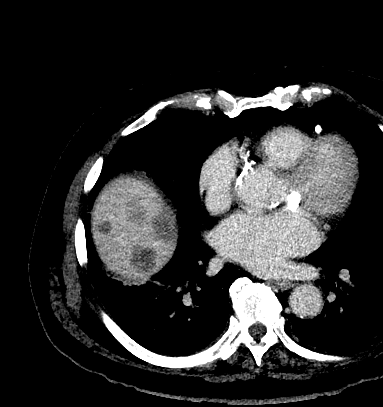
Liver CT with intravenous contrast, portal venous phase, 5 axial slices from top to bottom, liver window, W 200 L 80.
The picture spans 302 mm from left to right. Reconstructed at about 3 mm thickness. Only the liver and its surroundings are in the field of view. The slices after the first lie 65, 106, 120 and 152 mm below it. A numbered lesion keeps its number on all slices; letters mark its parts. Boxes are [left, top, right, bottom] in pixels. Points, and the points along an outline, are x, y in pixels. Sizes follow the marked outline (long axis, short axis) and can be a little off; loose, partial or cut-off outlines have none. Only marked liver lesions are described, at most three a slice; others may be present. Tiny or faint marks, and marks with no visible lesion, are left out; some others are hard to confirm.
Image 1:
This slice shows four marked areas, which belong to two liver lesions. (1a) Hypoattenuating, poorly enhancing part in the right hepatic lobe, at (164, 225). It is larger on the slices below. (2) Round poorly enhancing, hypoattenuating lesion, 22 x 21 mm, in the right liver lobe, toward the back, within [130, 246, 155, 272]. (1b) Oval hypoattenuating part in the right lobe, at (136, 212). This slice passes near its upper end. Part 1a is hypoattenuating to the liver parenchyma by about 45 HU (55 versus 100 HU).
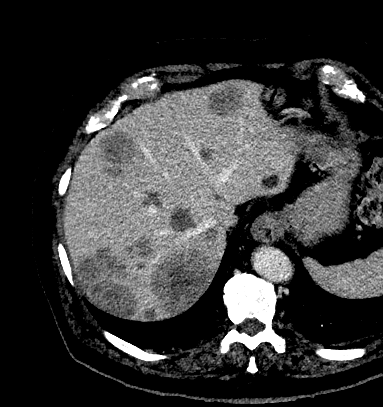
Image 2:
This slice shows ten marked areas, which belong to seven liver lesions. (3a) Oval hypoattenuating, poorly enhancing part, 59 x 42 mm, mainly in the right lobe, subcapsular, within [150, 248, 215, 313]. (3b) 60 x 40 mm hypoattenuating, poorly enhancing part in the right hepatic lobe, posteriorly, abutting the liver capsule, within [77, 247, 139, 317]. (4) 38 x 31 mm hypoattenuating mass lesion in the right lobe, toward the front, within [98, 130, 137, 177]. Part 3a's attenuation is about 55 HU; the adjacent liver is about 95 HU.
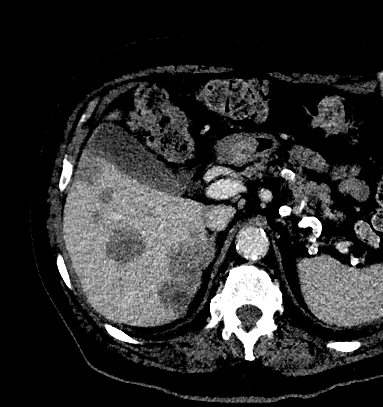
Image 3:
There are five marked areas on this slice; they are parts of four liver lesions. (3a) 66 x 33 mm hypoattenuating, poorly enhancing part mainly in the right lobe, subcapsular, within [158, 232, 212, 313]. (3b) Rounded hypoattenuating, poorly enhancing part, 34 x 32 mm, in the right hepatic lobe, within [105, 222, 144, 263]. (5) Hypoattenuating mass in the right liver lobe, at (89, 171). Part 3a's attenuation is about 60 HU; the adjacent liver is about 100 HU.
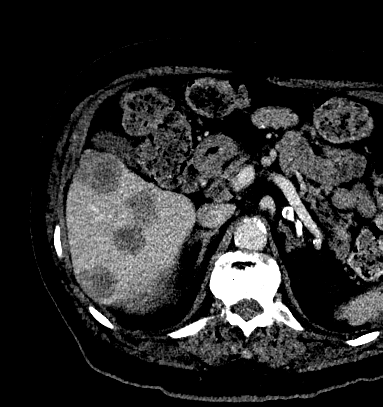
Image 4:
Three marked liver lesions are seen on this slice. (3) Lobulated hypoattenuating, poorly enhancing mass, in the right hepatic lobe, at (129, 239). This slice passes near its lower end. (5) 38 x 34 mm poorly enhancing, hypoattenuating mass lesion in the right hepatic lobe, within [75, 152, 122, 193]. (6) Hypoattenuating, poorly enhancing mass, 33 x 26 mm, in the right hepatic lobe, toward the back, within [78, 266, 117, 299]. Lesion 3 is hypoattenuating to the liver parenchyma by about 40 HU (60 versus 100 HU). It could be a cluster of lesions or two adjacent lesions that have merged.
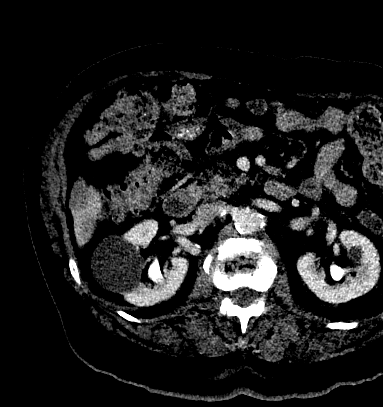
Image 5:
Two focal liver lesions are marked on this slice. (7) Oval hypoattenuating focal lesion, in the right liver lobe, abutting the liver capsule, at (87, 228). It is larger on the slices above. (5) Poorly enhancing, hypoattenuating lesion in the right hepatic lobe, at (80, 197). This slice passes near its lower end. Lesion 7's attenuation is about 65 HU; the adjacent liver is about 90 HU.
Impression: More than 15 liver lesions are marked in the scan in both lobes. The largest has a longest axial diameter of 110 mm over all slices, spans 117 mm from top to bottom and holds about 260 mL.